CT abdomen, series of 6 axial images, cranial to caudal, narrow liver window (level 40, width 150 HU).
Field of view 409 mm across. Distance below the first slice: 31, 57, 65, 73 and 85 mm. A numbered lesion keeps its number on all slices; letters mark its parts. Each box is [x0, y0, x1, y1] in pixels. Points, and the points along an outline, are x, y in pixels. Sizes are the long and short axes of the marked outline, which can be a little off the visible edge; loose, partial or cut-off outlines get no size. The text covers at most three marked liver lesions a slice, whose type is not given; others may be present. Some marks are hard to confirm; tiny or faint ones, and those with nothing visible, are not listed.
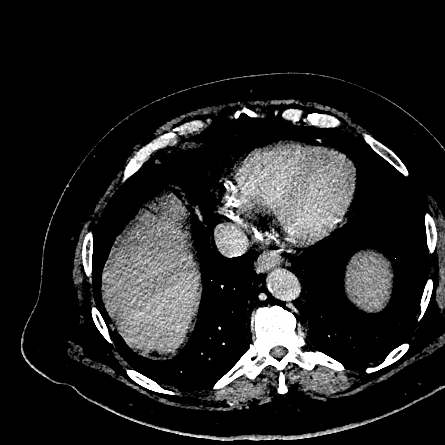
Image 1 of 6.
No marked lesion here.
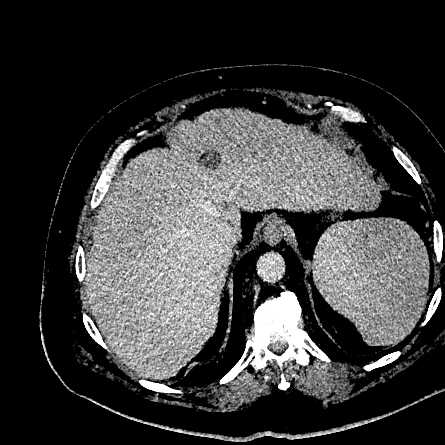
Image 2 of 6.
(1) Round lesion in the liver, about 2.1 x 2.0 cm. Location on the image: [199, 149, 220, 169].
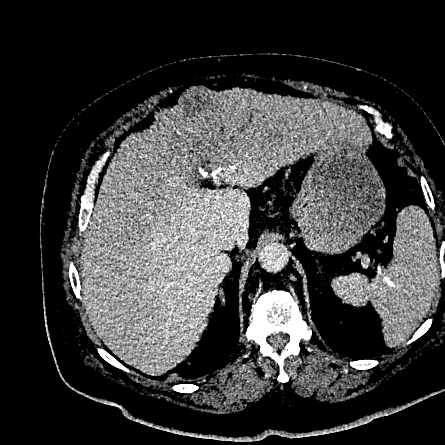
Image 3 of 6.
(2) There is a round lesion in the liver, abutting the liver capsule, measuring about 2.7 x 2.5 cm. It lies within [181, 88, 209, 115].
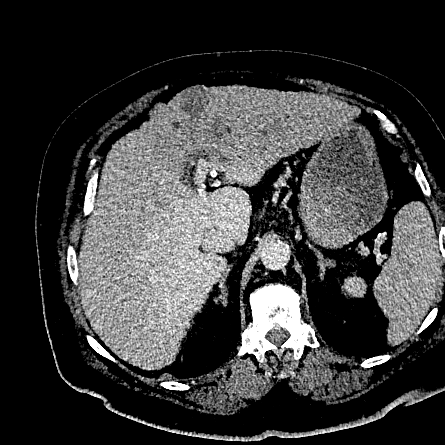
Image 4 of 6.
Two marked liver lesions are seen on this slice. (2) 2.9 x 2.6 cm rounded lesion in the liver, abutting the liver capsule, within [180, 87, 208, 116]. (3) Lesion, 0.6 cm, in the liver, within [173, 122, 179, 127]. At this size, lesion 3 is too small to characterize.
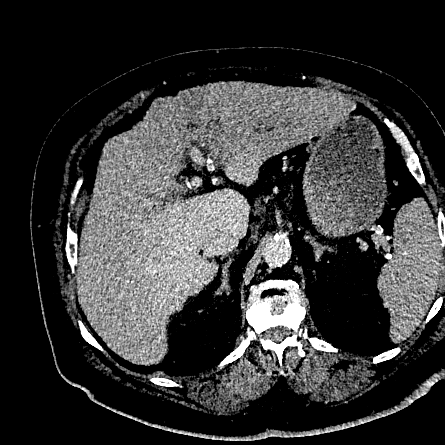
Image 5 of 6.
Two focal liver lesions are marked on this slice. (2) 2.2 x 2.2 cm rounded lesion in the liver, within [181, 90, 203, 112]. (4) Focal lesion, in the liver, at (192, 125).
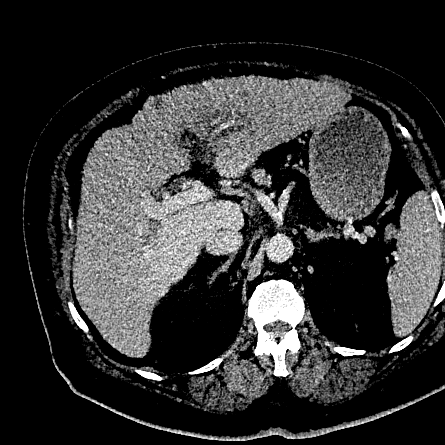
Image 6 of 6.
Two focal liver lesions are marked on this slice. (5) Focal lesion mostly in the left hepatic lobe, at (213, 123). (6) 1.0 x 0.8 cm focal lesion in the liver, within [154, 97, 162, 107].
Summary: These slices show six marked liver lesions. The largest is 2.9 x 2.9 x 3.3 cm in extent (transverse x anteroposterior x craniocaudal), about 12 mL.